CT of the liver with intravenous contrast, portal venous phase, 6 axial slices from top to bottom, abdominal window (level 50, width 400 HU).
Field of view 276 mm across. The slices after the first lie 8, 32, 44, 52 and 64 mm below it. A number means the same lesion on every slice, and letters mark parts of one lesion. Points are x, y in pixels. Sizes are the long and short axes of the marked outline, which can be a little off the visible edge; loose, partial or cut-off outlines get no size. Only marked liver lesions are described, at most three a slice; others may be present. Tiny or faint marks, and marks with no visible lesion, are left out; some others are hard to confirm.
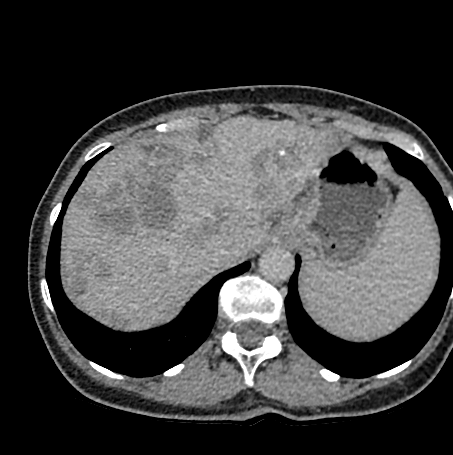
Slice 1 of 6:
This slice shows at least four marked areas, which belong to at least two liver lesions. (1a) Lobulated hypoattenuating part mostly in the right hepatic lobe, 7.1 x 4.5 cm overall, at (142, 199). (1b) Hypoattenuating part, in the right liver lobe, subcapsular, at (84, 269). (2) Lobulated hypoattenuating mass lesion in the liver, at (263, 163). Part 1a is hypoattenuating to the liver parenchyma by about 30 HU (55 versus 85 HU). It is partially enhancing, ranging from about 20 to 85 HU.
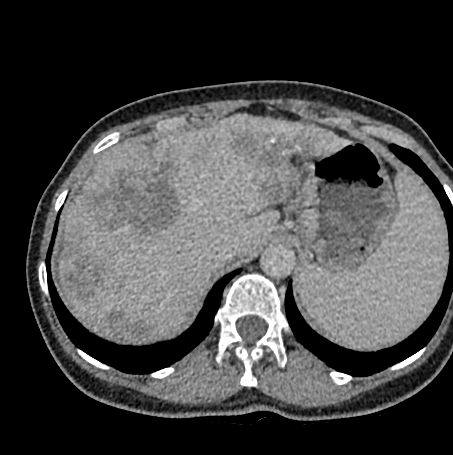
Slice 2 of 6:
There are five marked areas on this slice; they are parts of four liver lesions. (1a) Hypoattenuating part, 6.4 x 4.8 cm, mainly in the right lobe, at (144, 201). (2) Lobulated hypoattenuating mass lesion, mostly in the left hepatic lobe, at (273, 186). (1b) Hypoattenuating part, 3.8 x 3.2 cm, in the right liver lobe, at (87, 274). Part 1a measures about 50 HU against about 90 HU in the liver around it. It enhances only in part, measuring from about 20 to 90 HU.
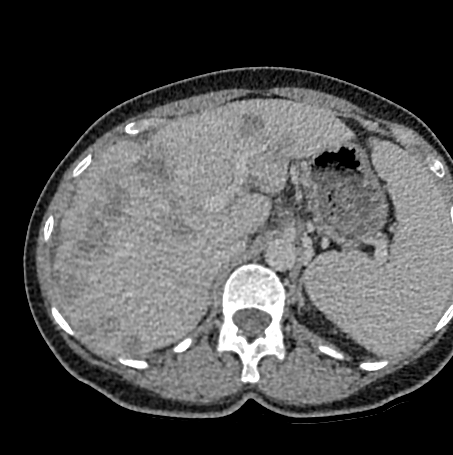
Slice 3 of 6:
There are at least seven marked areas on this slice; they are parts of at least five liver lesions. (1a) Hypoattenuating part in the right hepatic lobe, 8.4 x 2.6 cm overall, at (99, 218). (1b) 2.5 x 2.2 cm rounded hypoattenuating part in the liver, at (155, 167). (2) Poorly enhancing, hypoattenuating focal lesion in the left liver lobe, at (250, 126). It is larger on the slices above. Part 1a measures about 60 HU against about 85 HU in the liver around it. It is partially enhancing, ranging from about 30 to 90 HU.
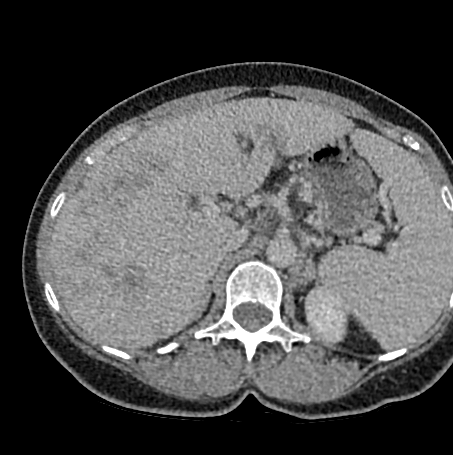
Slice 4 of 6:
There are at least five marked areas on this slice; they are parts of at least two liver lesions. (1a) Hypoattenuating part, mostly in the right hepatic lobe, at (113, 194). (1b) Lobulated poorly enhancing, hypoattenuating part in the right liver lobe, 2.5 x 1.5 cm overall, at (132, 279). (1c) Hypoattenuating part, in the right liver lobe, at (90, 250). Part 1a's attenuation is about 70 HU; the adjacent liver is about 90 HU. It shows heterogeneous contrast enhancement, from about 40 to 100 HU.
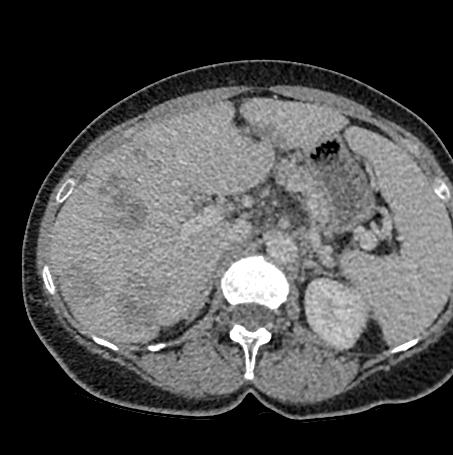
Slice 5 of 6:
There are at least four marked areas on this slice; they are parts of at least two liver lesions. (1a) Hypoattenuating part, 3.6 x 2.5 cm, in the right lobe, at (124, 211). (1b) 3.4 x 2.6 cm hypoattenuating part in the right hepatic lobe, at (136, 304). (1c) 2.4 x 2.0 cm hypoattenuating part in the right liver lobe, at (83, 285). Part 1a's attenuation is about 60 HU; the adjacent liver is about 95 HU. It is partially enhancing, ranging from about 25 to 95 HU.
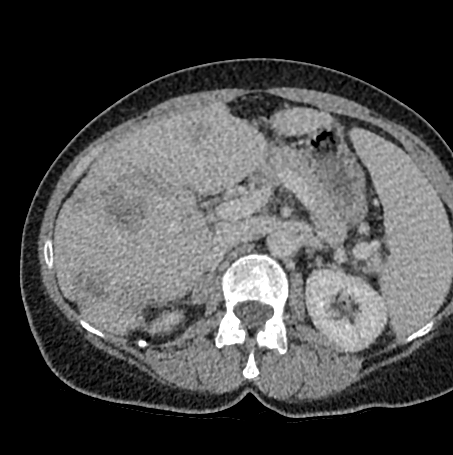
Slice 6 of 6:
This slice shows four marked areas, which belong to two liver lesions. (1a) Hypoattenuating part, in the right lobe, at (88, 286). (1b) Lobulated hypoattenuating part in the right lobe, at (128, 213). (3) Round hypoattenuating lesion, 1.3 x 1.1 cm, in the liver, at (199, 130). Part 1a measures about 60 HU against about 90 HU in the liver around it. It is partially enhancing, ranging from about 25 to 90 HU.
Impression: Eight marked liver lesions are seen on these slices in both lobes.